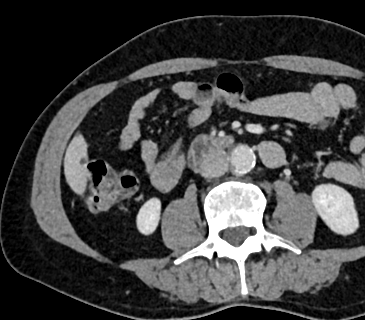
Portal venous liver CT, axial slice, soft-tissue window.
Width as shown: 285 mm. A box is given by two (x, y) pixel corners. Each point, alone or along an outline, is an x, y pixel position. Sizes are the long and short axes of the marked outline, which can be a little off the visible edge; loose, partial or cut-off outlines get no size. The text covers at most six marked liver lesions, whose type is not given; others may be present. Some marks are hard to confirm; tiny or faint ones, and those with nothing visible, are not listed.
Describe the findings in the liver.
A hypoattenuating lesion is seen in the right liver lobe; it measures about 0.5 cm on this slice. It is too small to characterize.
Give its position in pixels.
Position: (80, 159)-(84, 163).